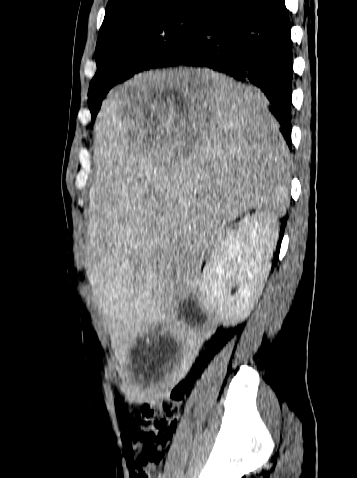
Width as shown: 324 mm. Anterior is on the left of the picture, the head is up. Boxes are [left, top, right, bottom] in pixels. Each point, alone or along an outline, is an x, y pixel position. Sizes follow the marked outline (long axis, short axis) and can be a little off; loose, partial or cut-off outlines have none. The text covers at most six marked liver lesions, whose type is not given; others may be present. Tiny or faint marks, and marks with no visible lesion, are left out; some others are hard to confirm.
CT of the liver, sagittal reformat, narrow liver window (level 60, width 150 HU).
Three focal liver lesions are marked on this plane. (1) Large mildly hypoattenuating lesion mainly in the right lobe, at (165, 120). (2) 64 by 45 mm hypoattenuating mass lesion in the right lobe, within [127, 324, 180, 389]. (3) Oval hypoattenuating lesion in the right liver lobe, at (190, 311). Only its margin lies in this plane. Lesion 1 measures about 60 HU against about 75 HU in the liver around it.